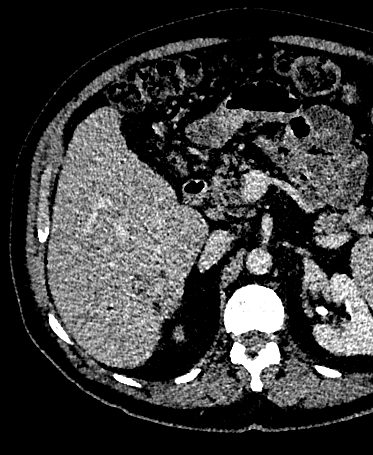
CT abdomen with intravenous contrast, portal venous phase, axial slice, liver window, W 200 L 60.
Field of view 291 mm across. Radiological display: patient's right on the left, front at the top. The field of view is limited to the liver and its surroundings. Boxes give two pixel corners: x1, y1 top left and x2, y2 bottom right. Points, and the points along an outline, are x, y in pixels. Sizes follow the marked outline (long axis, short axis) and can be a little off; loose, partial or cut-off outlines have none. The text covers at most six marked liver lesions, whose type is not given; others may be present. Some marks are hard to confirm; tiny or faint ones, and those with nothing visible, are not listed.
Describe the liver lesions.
A mildly hypoattenuating lesion is seen in the right hepatic lobe.
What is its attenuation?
It measures about 60 HU against about 75 HU in the liver around it. It enhances only in part, measuring from about 0 to 100 HU.
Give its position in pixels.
Position: (154, 290).